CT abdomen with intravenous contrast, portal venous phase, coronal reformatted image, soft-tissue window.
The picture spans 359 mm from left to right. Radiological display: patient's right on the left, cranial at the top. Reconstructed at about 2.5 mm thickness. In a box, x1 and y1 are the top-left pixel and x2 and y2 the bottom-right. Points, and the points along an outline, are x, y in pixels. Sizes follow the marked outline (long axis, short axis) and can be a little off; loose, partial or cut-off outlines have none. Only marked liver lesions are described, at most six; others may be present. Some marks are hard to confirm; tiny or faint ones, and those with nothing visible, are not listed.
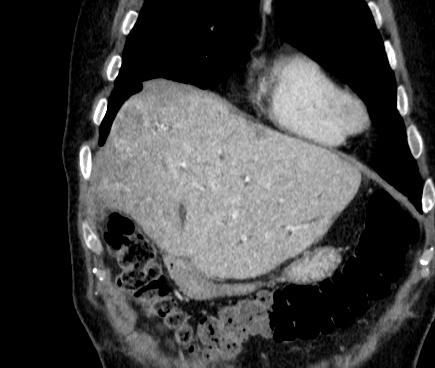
On this image: Two focal liver lesions are marked on this plane. (1) Round hypoattenuating lesion, mostly in the right hepatic lobe, abutting the liver capsule, at (129, 124). Only its margin lies in this plane. (2) 11 by 9 mm round hypoattenuating lesion in the left liver lobe, outline 258,127 260,127 265,131 265,136 261,137 260,139 258,139 255,136 255,130. Lesion 1 measures about 80 HU against about 105 HU in the liver around it.
IMPRESSION: Multiple liver lesions in both lobes.